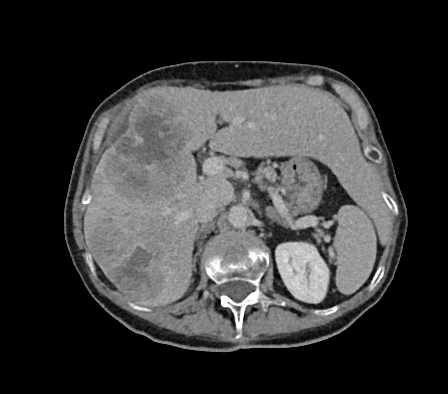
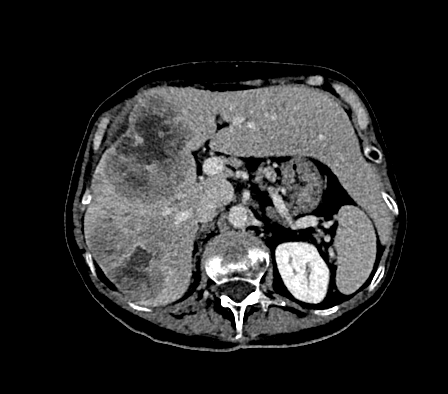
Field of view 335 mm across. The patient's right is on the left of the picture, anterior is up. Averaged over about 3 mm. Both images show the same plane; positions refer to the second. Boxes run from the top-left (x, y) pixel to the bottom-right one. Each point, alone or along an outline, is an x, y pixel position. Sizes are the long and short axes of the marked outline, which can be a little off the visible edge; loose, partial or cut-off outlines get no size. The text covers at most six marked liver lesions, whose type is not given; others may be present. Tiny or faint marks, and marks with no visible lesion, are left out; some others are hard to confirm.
Portal venous CT of the liver, transverse slice, shown in an abdominal window and a narrow liver window.
Two focal liver lesions are marked on this slice. (1) Hypoattenuating lesion, 8.3 x 6.4 cm, in the liver, outline 151,93 164,95 178,106 180,118 190,129 192,134 185,149 190,160 190,167 184,179 174,189 171,195 152,202 144,202 128,198 116,190 105,173 104,160 114,149 117,139 129,130 134,112 142,104 145,96. (2) Lobulated hypoattenuating lesion in the right hepatic lobe, 7.2 x 4.3 cm overall, outline 106,217 111,217 123,230 127,238 125,253 127,255 137,247 147,248 157,245 161,249 164,284 160,293 153,299 139,301 130,291 114,281 110,271 120,259 112,264 106,264 92,252 88,237 89,231. Lesion 1 measures about 60 HU against about 90 HU in the liver around it. It enhances only in part, measuring from about 25 to 80 HU.